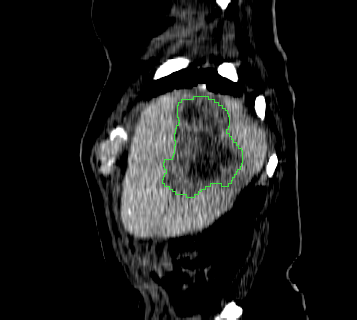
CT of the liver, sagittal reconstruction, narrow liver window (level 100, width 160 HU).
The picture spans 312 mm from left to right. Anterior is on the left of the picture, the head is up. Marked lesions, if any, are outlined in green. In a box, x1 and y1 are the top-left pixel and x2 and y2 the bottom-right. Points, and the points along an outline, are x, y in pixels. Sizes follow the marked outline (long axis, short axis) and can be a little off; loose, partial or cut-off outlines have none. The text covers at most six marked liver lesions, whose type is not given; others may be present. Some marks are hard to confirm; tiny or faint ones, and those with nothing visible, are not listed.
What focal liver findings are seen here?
This plane shows a hypoattenuating mass in the right liver lobe, about 89 x 62 mm overall.
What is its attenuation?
It is hypoattenuating to the liver parenchyma by about 45 HU (60 versus 105 HU). Its attenuation is heterogeneous, from about 30 to 85 HU. It may consist of adjoining lesions.